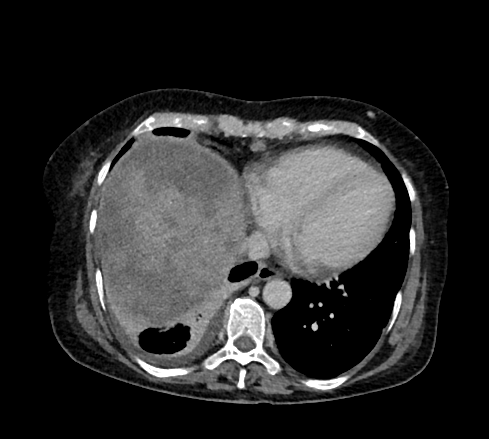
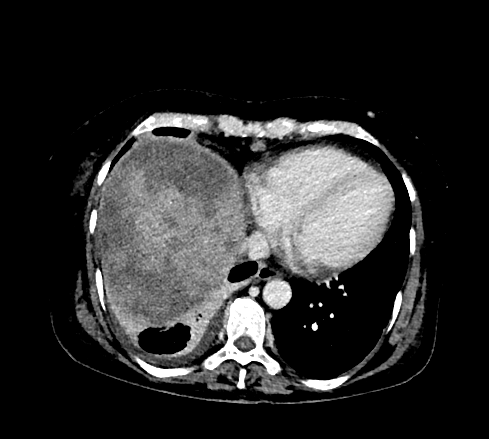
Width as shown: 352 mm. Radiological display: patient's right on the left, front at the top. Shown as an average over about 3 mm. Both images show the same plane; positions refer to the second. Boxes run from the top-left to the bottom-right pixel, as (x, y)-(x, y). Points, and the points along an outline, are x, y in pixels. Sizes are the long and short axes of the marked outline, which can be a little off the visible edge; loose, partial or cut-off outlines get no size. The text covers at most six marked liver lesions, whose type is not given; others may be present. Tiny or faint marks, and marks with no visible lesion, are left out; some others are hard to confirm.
Liver CT, transverse slice, shown in an abdominal window and a narrow liver window.
One marked liver lesion appears as two separate parts on this slice. (1a) Large hypoattenuating part, mainly in the right lobe, at (166, 288). (1b) Large lobulated hypoattenuating part in the liver, at (203, 180). Part 1a is hypoattenuating to the liver parenchyma by about 25 HU (40 versus 65 HU). Its outline is notched, as when neighboring lesions touch.